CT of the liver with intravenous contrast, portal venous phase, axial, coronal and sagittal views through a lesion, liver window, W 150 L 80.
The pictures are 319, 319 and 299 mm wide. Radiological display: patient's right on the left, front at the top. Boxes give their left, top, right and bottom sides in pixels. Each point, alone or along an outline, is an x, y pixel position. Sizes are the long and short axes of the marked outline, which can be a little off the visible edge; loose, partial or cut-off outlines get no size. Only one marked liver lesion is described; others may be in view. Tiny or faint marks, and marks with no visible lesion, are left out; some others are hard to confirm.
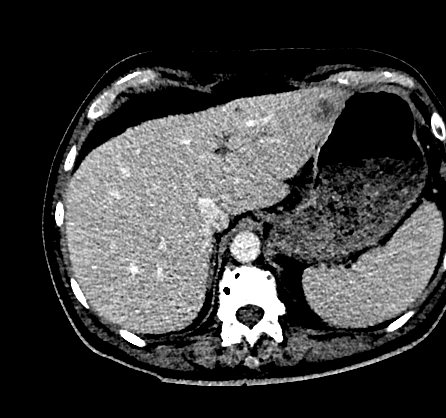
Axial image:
A hypoattenuating lesion is seen in the left liver lobe; it measures about 1.7 x 1.6 cm on this slice. Its attenuation is about 60 HU; the adjacent liver is about 90 HU. Outline: (321, 100) (328, 101) (334, 108) (335, 114) (328, 121) (316, 121) (312, 117) (313, 111).
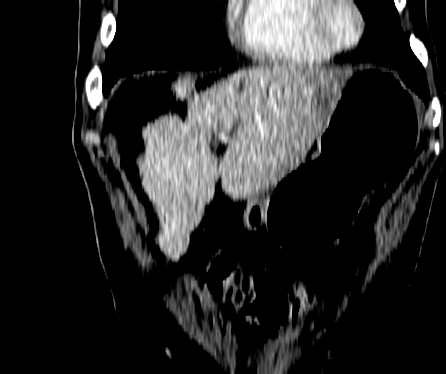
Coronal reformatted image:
Position: (323, 100).
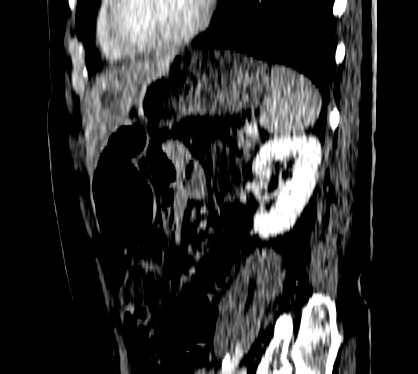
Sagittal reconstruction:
1.8 x 1.6 cm. Its outline runs through (101, 91) (121, 91) (122, 97) (119, 107) (116, 108) (116, 111) (110, 111) (109, 107) (104, 107) (104, 105) (101, 104).
Summary: Hypoattenuating lesion in the left liver lobe.